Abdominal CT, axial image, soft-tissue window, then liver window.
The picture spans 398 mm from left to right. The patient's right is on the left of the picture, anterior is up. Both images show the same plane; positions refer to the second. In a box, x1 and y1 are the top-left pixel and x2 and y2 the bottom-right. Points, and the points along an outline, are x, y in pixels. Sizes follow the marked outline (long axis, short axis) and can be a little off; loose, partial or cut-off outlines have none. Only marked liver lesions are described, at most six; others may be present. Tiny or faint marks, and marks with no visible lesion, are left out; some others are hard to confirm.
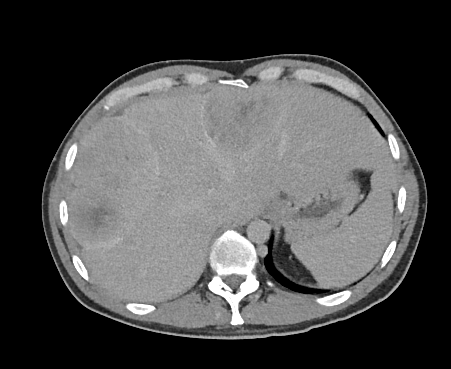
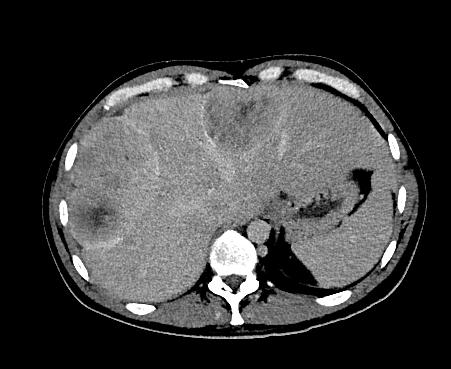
This slice shows three marked areas, which belong to two liver lesions. (1a) 11.2 x 7.1 cm ovoid heterogeneous part mainly in the right lobe, within x1=72 y1=120 x2=155 y2=239. (2) 6.5 x 5.9 cm hypoattenuating lesion in the left liver lobe, within x1=204 y1=89 x2=275 y2=151. (1b) Slightly hypoattenuating part, in the liver, at (211, 178).